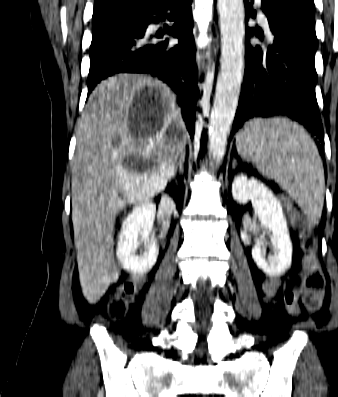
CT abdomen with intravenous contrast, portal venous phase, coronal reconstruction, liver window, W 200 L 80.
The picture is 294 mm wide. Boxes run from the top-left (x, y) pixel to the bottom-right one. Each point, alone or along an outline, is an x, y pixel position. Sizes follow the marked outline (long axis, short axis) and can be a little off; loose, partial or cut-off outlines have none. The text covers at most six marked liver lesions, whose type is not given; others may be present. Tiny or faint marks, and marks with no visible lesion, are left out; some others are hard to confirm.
FINDINGS: This plane shows three marked areas, which belong to two liver lesions. (1a) Large part with heterogeneous enhancement mainly in the right lobe, at (141, 175). (2) Hypoattenuating, poorly enhancing focal lesion, 10 x 9 mm, in the right lobe, outline 113,135 120,135 121,138 120,144 117,144 116,147 115,144 112,144. (1b) Hypoattenuating part in the right lobe, at (122, 195). Part 1a enhances only in part, measuring from about 25 to 140 HU. It may consist of adjoining lesions.
IMPRESSION: Multiple liver lesions in the right lobe.